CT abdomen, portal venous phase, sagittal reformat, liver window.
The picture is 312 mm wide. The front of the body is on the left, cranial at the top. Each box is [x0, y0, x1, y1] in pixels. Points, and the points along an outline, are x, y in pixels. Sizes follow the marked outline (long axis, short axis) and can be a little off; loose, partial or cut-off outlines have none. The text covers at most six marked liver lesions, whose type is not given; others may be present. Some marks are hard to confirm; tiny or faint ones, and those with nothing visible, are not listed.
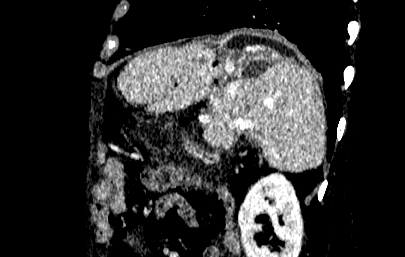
This plane shows a hypoattenuating mass in the right lobe. It measures about 65 HU against about 95 HU in the liver around it. It enhances only in part, measuring from about 35 to 115 HU. Location on the image: (255, 60).